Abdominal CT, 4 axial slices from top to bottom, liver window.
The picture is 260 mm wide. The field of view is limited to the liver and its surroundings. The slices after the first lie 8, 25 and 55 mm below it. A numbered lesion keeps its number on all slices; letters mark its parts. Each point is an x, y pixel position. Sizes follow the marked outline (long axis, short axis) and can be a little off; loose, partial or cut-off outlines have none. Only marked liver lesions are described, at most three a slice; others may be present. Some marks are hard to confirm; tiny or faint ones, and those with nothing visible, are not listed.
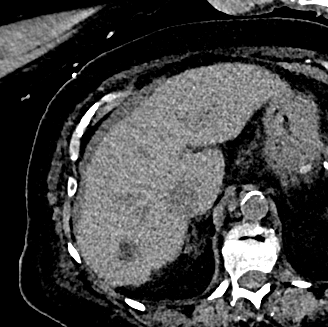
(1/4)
(1) There is a hypoattenuating lesion in the right hepatic lobe, toward the back, measuring about 18 x 17 mm. It measures about 10 HU against about 50 HU in the liver around it.
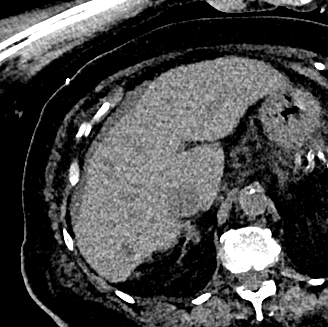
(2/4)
(1) An ovoid hypoattenuating lesion is seen in the right lobe, toward the back. It is larger on the slices above. It measures about 15 HU against about 50 HU in the liver around it. It lies at (127, 251).
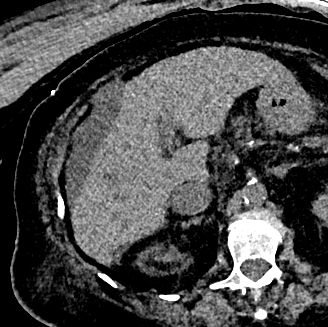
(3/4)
No marked lesion here. Liver attenuation is about 50 HU.
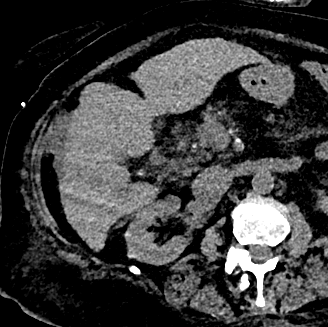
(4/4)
No focal liver lesion is marked on this slice. The liver measures about 50 HU.
Impression: One liver lesion is marked in the scan in the right lobe. It is 1.7 x 1.7 x 1.7 cm in extent (transverse x anteroposterior x craniocaudal), about 2.6 mL.